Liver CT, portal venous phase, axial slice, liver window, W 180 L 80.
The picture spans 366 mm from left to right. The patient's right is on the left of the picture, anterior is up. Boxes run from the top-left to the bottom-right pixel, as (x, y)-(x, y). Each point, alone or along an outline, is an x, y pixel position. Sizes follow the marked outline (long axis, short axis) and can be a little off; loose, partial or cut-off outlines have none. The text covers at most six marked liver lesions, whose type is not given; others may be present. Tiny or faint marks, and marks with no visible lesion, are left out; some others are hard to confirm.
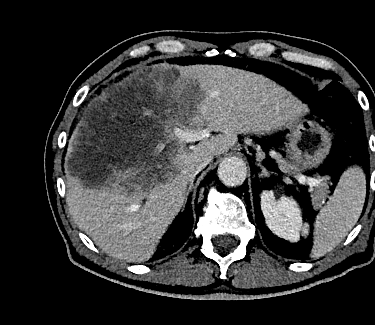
This slice shows a hypoattenuating, poorly enhancing mass lesion mostly in the right hepatic lobe, about 155 by 107 mm. It is hypoattenuating to the liver parenchyma by about 55 HU (35 versus 90 HU). Outline: (155, 66) (176, 68) (181, 77) (195, 79) (205, 93) (193, 119) (193, 127) (173, 125) (169, 128) (170, 136) (178, 144) (174, 161) (178, 174) (148, 192) (131, 196) (116, 188) (83, 186) (77, 177) (68, 172) (67, 158) (88, 109) (113, 86) (145, 68).